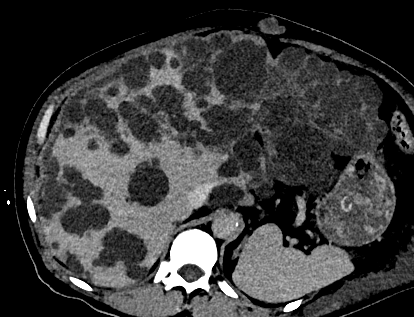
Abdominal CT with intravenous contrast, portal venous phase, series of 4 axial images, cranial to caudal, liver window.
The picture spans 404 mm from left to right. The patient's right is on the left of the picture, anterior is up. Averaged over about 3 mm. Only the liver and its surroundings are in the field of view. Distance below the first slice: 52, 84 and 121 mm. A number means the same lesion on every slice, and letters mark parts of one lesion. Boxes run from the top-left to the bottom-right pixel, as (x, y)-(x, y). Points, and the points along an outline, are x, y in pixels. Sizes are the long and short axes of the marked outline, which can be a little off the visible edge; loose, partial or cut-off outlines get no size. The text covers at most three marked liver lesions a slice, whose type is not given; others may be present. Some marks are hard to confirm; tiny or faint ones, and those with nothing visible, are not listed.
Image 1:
This slice shows eight marked areas, which belong to two liver lesions. (1a) Hypoattenuating part, 313 x 147 mm overall, mainly in the left lobe, within (61, 33)-(380, 192). (1b) Lobulated hypoattenuating part in the right hepatic lobe, 86 x 56 mm overall, within (40, 158)-(109, 234). (1c) Lobulated hypoattenuating part in the right lobe, posteriorly, 56 x 53 mm overall, within (92, 227)-(146, 278). Part 1a measures about 15 HU against about 70 HU in the liver around it. It may consist of adjoining lesions.
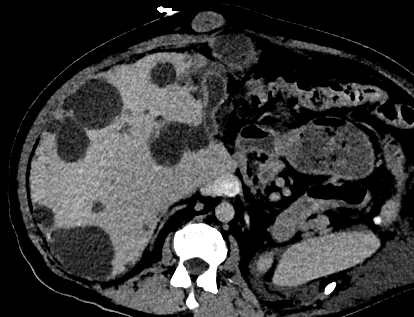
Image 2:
This slice shows eight marked areas, which belong to three liver lesions. (1a) Lobulated hypoattenuating part, 89 x 53 mm overall, mainly in the right lobe, within (49, 78)-(122, 162). (1b) Lobulated hypoattenuating part, 100 x 55 mm overall, in the right liver lobe, subcapsular, outline (38, 206) (51, 209) (54, 229) (99, 227) (106, 231) (110, 236) (112, 246) (111, 276) (105, 280) (94, 280) (76, 276) (65, 270) (58, 263) (51, 249) (49, 241) (51, 230) (42, 228) (36, 221) (34, 211). (1c) Large hypoattenuating part, in the left liver lobe, at (204, 79). Part 1a measures about 15 HU against about 80 HU in the liver around it. It may consist of adjoining lesions.
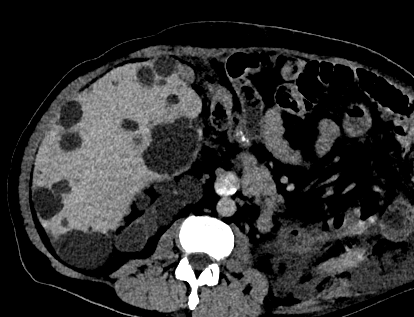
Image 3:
This slice shows at least nine marked areas, which belong to at least four liver lesions. (1a) Large hypoattenuating part in the liver, at (173, 146). It is larger on the slices above. (1b) Hypoattenuating part in the right hepatic lobe, toward the back, at (87, 251). This slice passes near its lower end. (1c) Hypoattenuating part, in the right lobe, at (70, 113). This slice passes near its lower end. Part 1a's attenuation is about 5 HU; the adjacent liver is about 75 HU.
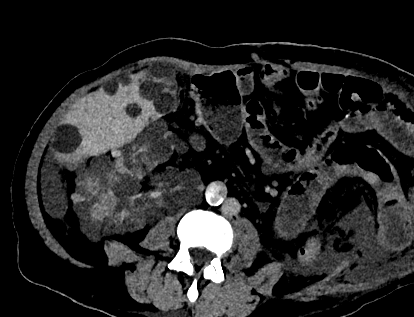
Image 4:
There are five marked areas on this slice; they are parts of three liver lesions. (1a) Hypoattenuating part mainly in the left lobe, at (163, 97). It is larger on the slices above. (2) Hypoattenuating lesion, 31 x 29 mm, in the right lobe, within (51, 124)-(81, 153). (1b) Lobulated hypoattenuating part in the liver, at (111, 85). This slice passes near its lower end. Part 1a's attenuation is about 10 HU; the adjacent liver is about 75 HU.
Conclusion: More than 15 liver lesions are marked in the scan in both lobes.